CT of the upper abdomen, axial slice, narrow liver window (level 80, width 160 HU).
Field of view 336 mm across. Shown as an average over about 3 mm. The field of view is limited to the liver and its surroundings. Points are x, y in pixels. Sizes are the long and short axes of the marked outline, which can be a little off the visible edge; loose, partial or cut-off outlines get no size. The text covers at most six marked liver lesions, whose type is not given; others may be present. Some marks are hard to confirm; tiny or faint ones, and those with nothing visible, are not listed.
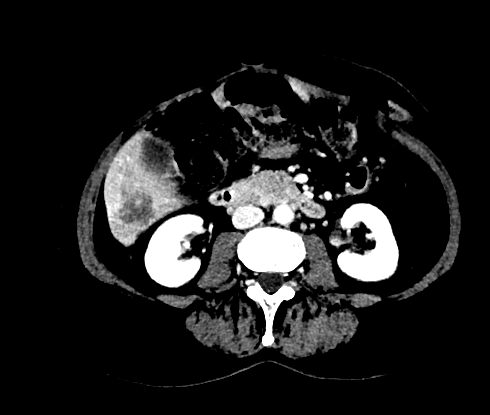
This slice shows a hypoattenuating lesion in the right lobe. Position: (136, 212).